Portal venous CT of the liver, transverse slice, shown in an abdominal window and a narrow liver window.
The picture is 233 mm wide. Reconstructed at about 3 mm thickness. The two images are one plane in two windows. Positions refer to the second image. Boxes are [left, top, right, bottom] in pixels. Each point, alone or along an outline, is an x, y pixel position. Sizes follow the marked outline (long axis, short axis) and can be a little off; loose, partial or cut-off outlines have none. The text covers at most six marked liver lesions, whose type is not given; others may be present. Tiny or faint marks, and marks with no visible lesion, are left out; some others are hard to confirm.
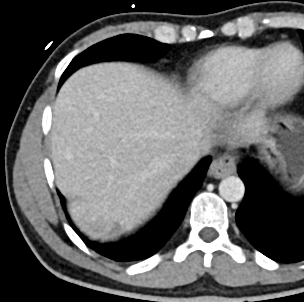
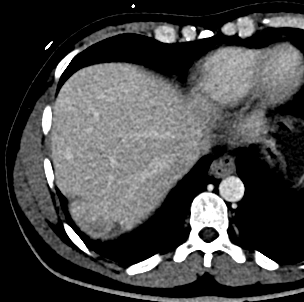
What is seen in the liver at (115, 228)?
Hypoattenuating lesion in the right hepatic lobe, toward the back. This slice passes near its upper end.
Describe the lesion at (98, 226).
Hypoattenuating lesion in the right hepatic lobe, toward the back. It is larger on the slices below. It measures about 85 HU against about 110 HU in the liver around it.